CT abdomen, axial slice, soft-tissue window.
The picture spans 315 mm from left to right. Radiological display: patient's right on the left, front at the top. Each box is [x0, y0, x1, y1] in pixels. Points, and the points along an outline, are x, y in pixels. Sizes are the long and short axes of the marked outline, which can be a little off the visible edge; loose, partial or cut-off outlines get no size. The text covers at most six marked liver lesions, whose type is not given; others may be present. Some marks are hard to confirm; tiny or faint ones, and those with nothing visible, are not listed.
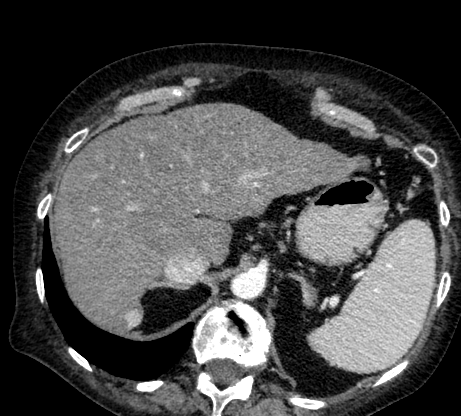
There is a hyperattenuating focal lesion in the right liver lobe, posteriorly, subcapsular, measuring about 9 mm. At this size it is too small to characterize. Its bounding box is [127, 312, 139, 324].